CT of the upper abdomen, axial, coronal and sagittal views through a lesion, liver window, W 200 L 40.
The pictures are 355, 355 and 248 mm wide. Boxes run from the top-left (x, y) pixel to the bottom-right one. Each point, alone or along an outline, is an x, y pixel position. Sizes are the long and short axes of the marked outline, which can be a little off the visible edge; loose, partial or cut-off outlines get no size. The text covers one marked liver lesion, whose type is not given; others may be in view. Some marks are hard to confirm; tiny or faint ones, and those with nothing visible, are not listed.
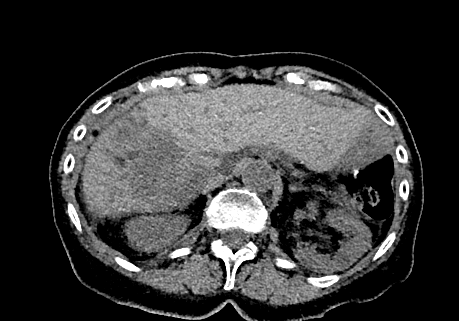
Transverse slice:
This slice shows a large lesion mainly in the right lobe. Position: (150, 160).
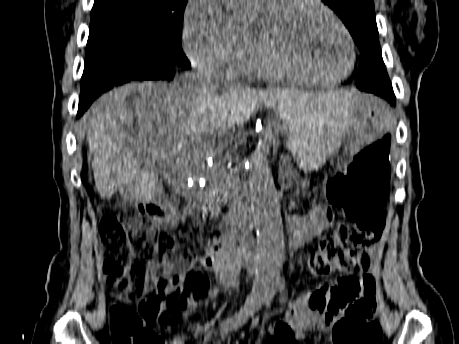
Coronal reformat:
Position: (149, 134).
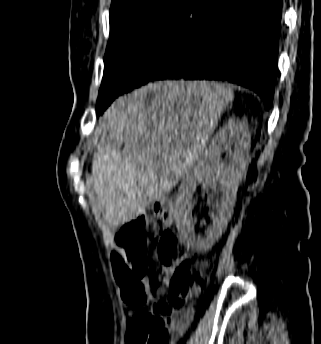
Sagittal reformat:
Position: (169, 127).
Conclusion: Large lesion mainly in the right lobe.